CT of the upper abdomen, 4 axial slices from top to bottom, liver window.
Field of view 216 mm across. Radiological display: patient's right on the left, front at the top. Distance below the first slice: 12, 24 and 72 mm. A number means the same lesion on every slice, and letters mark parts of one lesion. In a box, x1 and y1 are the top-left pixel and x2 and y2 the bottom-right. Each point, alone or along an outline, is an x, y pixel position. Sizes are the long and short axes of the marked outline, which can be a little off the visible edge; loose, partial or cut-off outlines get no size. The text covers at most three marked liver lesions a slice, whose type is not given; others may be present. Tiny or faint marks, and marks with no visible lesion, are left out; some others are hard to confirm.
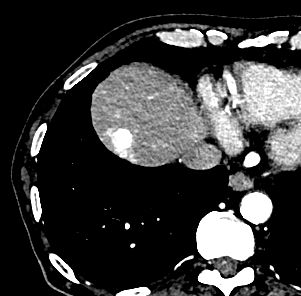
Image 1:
(1) This slice shows an oval hyperattenuating focal lesion in the right hepatic lobe, subcapsular, about 19 by 14 mm. Position: x1=112 y1=130 x2=130 y2=156.
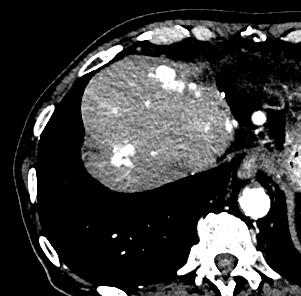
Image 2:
Three focal liver lesions are marked on this slice. (2) Hyperattenuating lesion, 26 by 13 mm overall, in the liver, outline 157,66 167,67 172,70 174,74 173,78 176,79 178,83 184,84 184,90 180,92 177,91 175,87 170,87 168,83 159,83 155,76 155,68. (1) Ovoid hyperattenuating lesion, 19 by 13 mm, in the right hepatic lobe, within x1=112 y1=146 x2=134 y2=166. (3) Hyperattenuating focal lesion, in the left hepatic lobe, at (192, 88). Lesion 2's outline is notched, as when neighboring lesions touch.
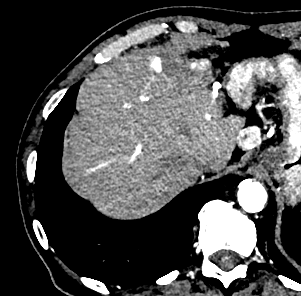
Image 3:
Two marked liver lesions are seen on this slice. (4) 12 by 8 mm hyperattenuating focal lesion in the liver, within x1=152 y1=58 x2=162 y2=73. (5) Hyperattenuating focal lesion in the left lobe, at (193, 66).
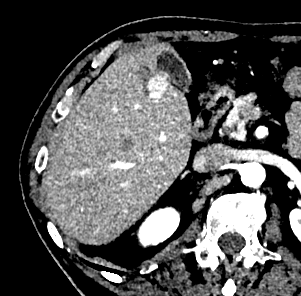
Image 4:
(6) A lobulated heterogeneous focal lesion is seen in the liver; it measures about 26 by 18 mm overall on this slice. It may consist of adjoining lesions. Position: x1=138 y1=66 x2=168 y2=99.
IMPRESSION: These slices show six marked liver lesions in both lobes. The largest by volume is 1.9 x 2.7 x 2.7 cm in extent (transverse x anteroposterior x craniocaudal), about 4 mL.